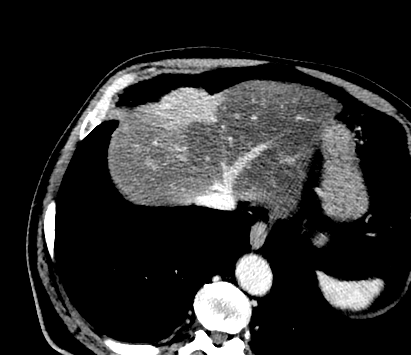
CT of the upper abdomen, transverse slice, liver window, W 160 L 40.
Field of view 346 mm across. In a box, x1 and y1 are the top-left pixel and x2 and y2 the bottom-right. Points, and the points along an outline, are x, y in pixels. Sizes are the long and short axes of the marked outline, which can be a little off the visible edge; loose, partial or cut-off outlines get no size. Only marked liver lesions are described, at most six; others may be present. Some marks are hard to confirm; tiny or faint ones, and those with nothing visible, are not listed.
This slice shows a mass lesion in the left hepatic lobe. Position: (203, 140).